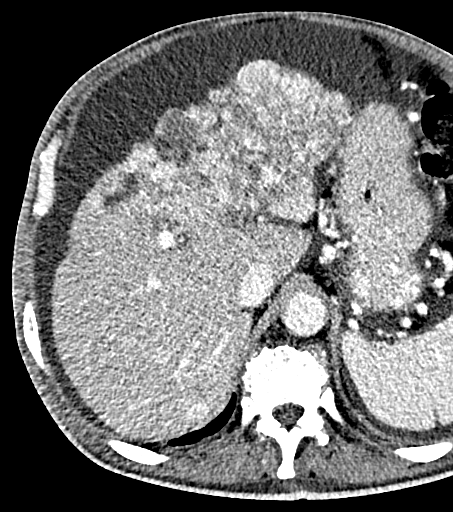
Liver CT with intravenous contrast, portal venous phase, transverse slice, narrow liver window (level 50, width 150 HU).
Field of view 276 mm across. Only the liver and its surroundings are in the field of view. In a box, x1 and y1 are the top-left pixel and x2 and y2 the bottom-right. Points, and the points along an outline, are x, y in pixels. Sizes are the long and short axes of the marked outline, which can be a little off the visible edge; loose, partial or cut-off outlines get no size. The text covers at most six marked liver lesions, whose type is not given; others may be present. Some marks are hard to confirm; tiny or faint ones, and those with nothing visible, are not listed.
{"findings": "Large lobulated lesion with heterogeneous contrast enhancement mainly in the left lobe.", "appearance": "It enhances only in part, measuring from about 35 to 110 HU. It could be a cluster of lesions or two adjacent lesions that have merged.", "position": "(264, 140).", "impression": "Large lobulated lesion with heterogeneous contrast enhancement mainly in the left lobe."}